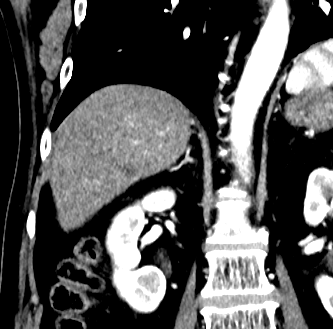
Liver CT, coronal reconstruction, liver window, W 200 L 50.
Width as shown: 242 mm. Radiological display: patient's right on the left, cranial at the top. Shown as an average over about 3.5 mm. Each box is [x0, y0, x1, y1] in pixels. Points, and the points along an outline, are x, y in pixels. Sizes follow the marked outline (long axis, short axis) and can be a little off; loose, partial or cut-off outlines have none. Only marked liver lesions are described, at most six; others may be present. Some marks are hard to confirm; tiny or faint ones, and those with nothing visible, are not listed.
On this image: This plane shows an ovoid hypoattenuating focal lesion in the right liver lobe, about 1.1 x 0.8 cm. Its attenuation is about 30 HU; the adjacent liver is about 65 HU. Position: [122, 165, 136, 177].
Conclusion: Ovoid hypoattenuating focal lesion, 1.1 cm, in the right liver lobe.